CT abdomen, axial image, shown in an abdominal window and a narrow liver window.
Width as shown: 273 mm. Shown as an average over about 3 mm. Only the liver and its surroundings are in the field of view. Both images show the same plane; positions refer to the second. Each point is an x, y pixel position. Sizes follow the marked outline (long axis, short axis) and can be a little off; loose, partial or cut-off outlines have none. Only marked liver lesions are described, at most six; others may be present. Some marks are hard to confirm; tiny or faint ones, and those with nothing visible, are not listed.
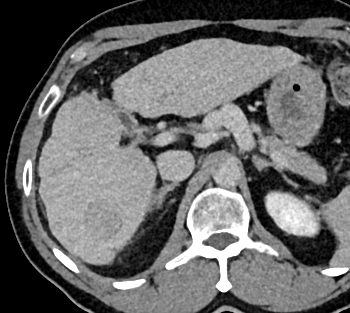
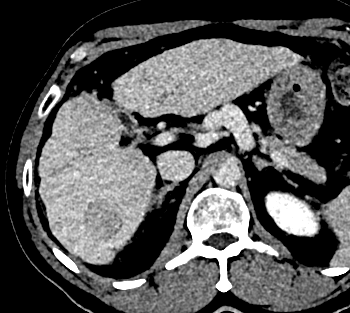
Findings: Oval hypoattenuating lesion in the right hepatic lobe, toward the back, about 3.2 x 2.4 cm. It measures about 95 HU against about 120 HU in the liver around it.
IMPRESSION: Oval hypoattenuating lesion in the right hepatic lobe, 3.2 cm on this slice.